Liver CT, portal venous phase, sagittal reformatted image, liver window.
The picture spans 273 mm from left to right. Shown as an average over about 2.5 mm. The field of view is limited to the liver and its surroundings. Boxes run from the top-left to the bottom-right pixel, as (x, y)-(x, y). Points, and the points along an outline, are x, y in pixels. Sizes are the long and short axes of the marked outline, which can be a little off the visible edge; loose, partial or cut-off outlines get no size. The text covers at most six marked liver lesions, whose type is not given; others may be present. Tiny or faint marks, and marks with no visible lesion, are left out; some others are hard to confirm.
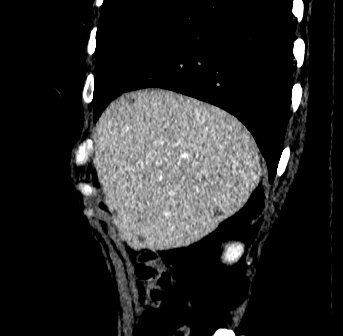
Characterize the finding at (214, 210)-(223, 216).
Hypoattenuating lesion in the right hepatic lobe, toward the back, about 0.8 x 0.6 cm. At this size it is too small to characterize.
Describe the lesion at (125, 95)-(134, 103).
Hypoattenuating lesion in the right liver lobe, anteriorly, about 0.8 x 0.6 cm. At this size it is too small to characterize.
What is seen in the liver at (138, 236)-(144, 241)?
Hypoattenuating lesion in the right hepatic lobe, about 0.6 cm. At this size it is too small to characterize.